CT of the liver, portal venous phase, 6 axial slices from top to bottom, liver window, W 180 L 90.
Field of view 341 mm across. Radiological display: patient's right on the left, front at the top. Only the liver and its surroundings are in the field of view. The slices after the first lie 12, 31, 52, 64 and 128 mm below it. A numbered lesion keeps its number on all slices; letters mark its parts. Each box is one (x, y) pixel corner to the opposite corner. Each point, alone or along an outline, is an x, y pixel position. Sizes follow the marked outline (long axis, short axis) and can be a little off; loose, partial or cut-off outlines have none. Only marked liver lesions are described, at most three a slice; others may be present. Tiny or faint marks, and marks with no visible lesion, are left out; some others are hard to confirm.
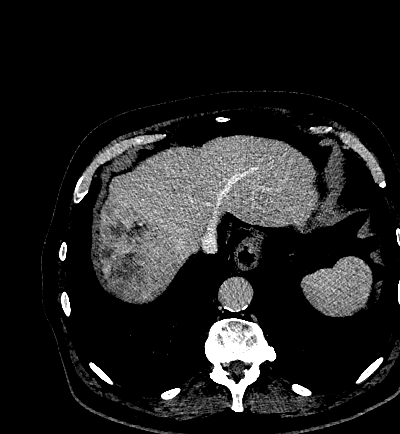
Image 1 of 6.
(1) Large lobulated hypoattenuating mass lesion in the right liver lobe. This slice passes near its upper end. It is hypoattenuating to the liver parenchyma by about 20 HU (70 versus 90 HU). Its outline is notched, as when neighboring lesions touch. Position: (127, 261).
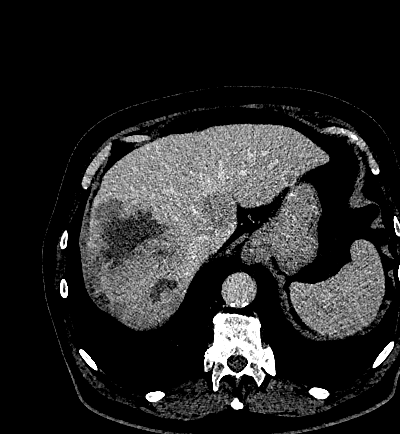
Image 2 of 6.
This slice shows two marked liver lesions. (1) Oval hypoattenuating mass, 117 by 83 mm, mostly in the right hepatic lobe, subcapsular, within (86, 199) to (185, 328). (2) Rounded hypoattenuating lesion, 34 by 31 mm, mainly in the left lobe, within (202, 193) to (235, 229). Lesion 1 measures about 70 HU against about 100 HU in the liver around it. It enhances only in part, measuring from about 25 to 100 HU.
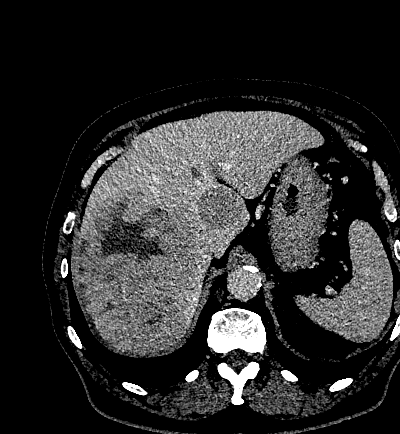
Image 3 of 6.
This slice shows at least three marked liver lesions. (1) Large faintly hypoattenuating mass lesion, mostly in the right hepatic lobe, at (136, 277). (2) Round hypoattenuating lesion, 40 by 35 mm, mainly in the left lobe, within (199, 187) to (242, 226). (3) 8 by 6 mm hypoattenuating lesion in the left lobe, within (192, 168) to (199, 177). Lesion 1's attenuation is about 75 HU; the adjacent liver is about 90 HU. It is partially enhancing, ranging from about 25 to 100 HU.
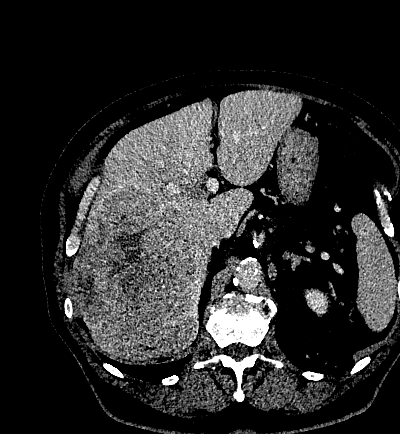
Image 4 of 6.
(1) A hypoattenuating lesion is seen mostly in the right hepatic lobe, subcapsular; it measures about 152 by 102 mm on this slice. Its attenuation is about 75 HU; the adjacent liver is about 95 HU. It lies within (73, 188) to (196, 364).
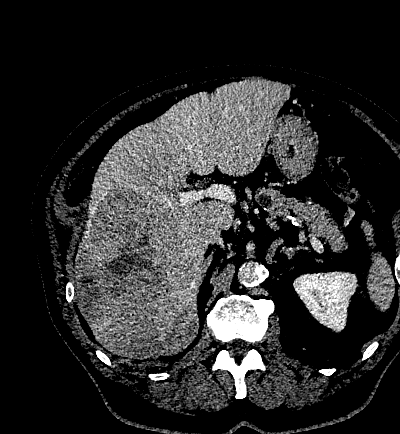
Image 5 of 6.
(1) This slice shows a large hypoattenuating mass lesion mostly in the right hepatic lobe, subcapsular. It is hypoattenuating to the liver parenchyma by about 20 HU (75 versus 95 HU). Location on the image: (137, 304).
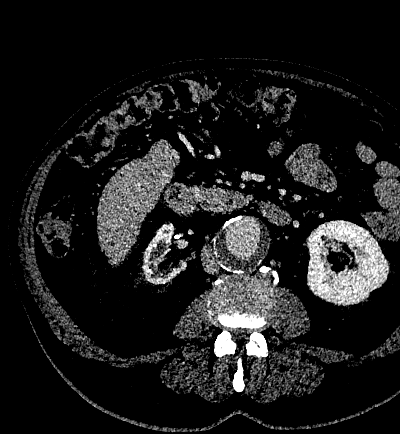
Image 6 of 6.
(4) Hypoattenuating lesion in the liver. This slice passes near its lower end. Its attenuation is about 65 HU; the adjacent liver is about 85 HU. Position: (164, 168).
Summary: Four marked liver lesions are seen on these slices in both lobes.